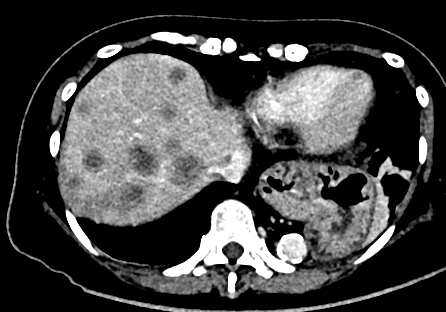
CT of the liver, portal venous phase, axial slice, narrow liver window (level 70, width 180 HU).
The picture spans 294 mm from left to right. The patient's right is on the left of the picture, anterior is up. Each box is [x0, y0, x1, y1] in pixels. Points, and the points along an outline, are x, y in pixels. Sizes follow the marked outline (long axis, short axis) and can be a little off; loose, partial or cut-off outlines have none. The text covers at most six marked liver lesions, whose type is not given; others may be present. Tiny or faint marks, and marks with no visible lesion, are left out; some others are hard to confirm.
- Findings: This slice shows eight marked liver lesions. (1) Hypoattenuating mass lesion, in the right lobe, at (125, 199). This slice passes near its upper end. (2) Lobulated hypoattenuating lesion in the liver, 35 by 25 mm overall, within [166, 140, 205, 188]. (3) 23 by 20 mm hypoattenuating, poorly enhancing lesion in the right liver lobe, within [129, 144, 160, 176]. (4) 15 by 14 mm round poorly enhancing, hypoattenuating focal lesion in the right liver lobe, within [83, 150, 103, 171]. (5) 12 by 11 mm round hypoattenuating, poorly enhancing lesion in the right liver lobe, within [66, 174, 81, 190]. (6) Round poorly enhancing, hypoattenuating lesion, 12 by 11 mm, in the liver, within [169, 67, 185, 83].
- Appearance: Lesion 1's attenuation is about 65 HU; the adjacent liver is about 90 HU.
- Impression: Eight liver lesions on this slice. All are hypoattenuating to the liver.